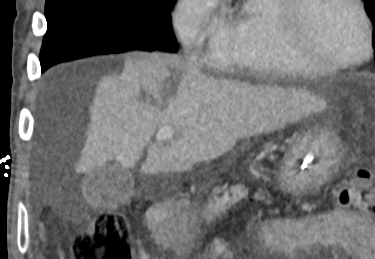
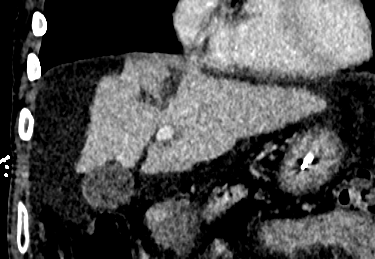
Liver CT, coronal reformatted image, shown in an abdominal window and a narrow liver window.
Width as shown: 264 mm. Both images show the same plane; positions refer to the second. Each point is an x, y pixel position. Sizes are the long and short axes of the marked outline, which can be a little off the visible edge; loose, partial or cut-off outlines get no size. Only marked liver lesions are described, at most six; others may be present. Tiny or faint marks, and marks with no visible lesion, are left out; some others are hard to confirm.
Findings: This plane shows two marked areas that join into one lesion outside it. (1a) Hypoattenuating part, in the liver, at (157, 99). (1b) Hypoattenuating part in the liver, at (135, 56). Part 1a is hypoattenuating to the liver parenchyma by about 40 HU (55 versus 95 HU). It is heterogeneous, ranging from about 35 to 85 HU. Its outline is notched, as when neighboring lesions touch.